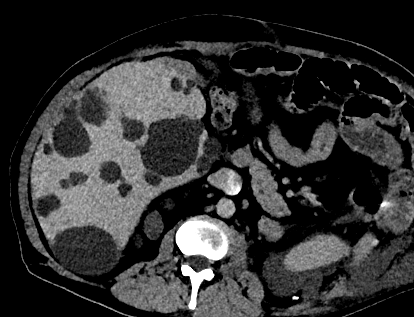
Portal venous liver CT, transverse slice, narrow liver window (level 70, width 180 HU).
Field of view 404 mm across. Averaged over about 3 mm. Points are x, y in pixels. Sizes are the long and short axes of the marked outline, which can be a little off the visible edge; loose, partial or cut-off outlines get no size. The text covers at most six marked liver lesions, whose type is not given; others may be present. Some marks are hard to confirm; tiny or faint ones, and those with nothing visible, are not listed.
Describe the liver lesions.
This slice shows nine marked areas, which belong to four liver lesions. (1a) Large lobulated hypoattenuating part in the liver, subcapsular, at (171, 148). It is larger on the slices above. (1b) Large hypoattenuating part, in the right liver lobe, at (70, 139). This slice passes near its lower end. (1c) Large hypoattenuating part in the right hepatic lobe, subcapsular, at (87, 250). This slice passes near its lower end. (1d) Lobulated hypoattenuating part in the left lobe, subcapsular, at (187, 78). This slice passes near its lower end. (1e) Hypoattenuating part, in the liver, at (133, 129). It is larger on the slices above. (2a) 2.5 x 1.9 cm ovoid hypoattenuating part in the right liver lobe, at (44, 205).
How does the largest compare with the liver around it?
Part 1a is hypoattenuating to the liver parenchyma by about 65 HU (10 versus 75 HU). It may consist of adjoining lesions. It is well circumscribed.